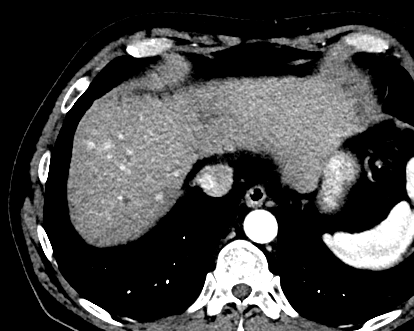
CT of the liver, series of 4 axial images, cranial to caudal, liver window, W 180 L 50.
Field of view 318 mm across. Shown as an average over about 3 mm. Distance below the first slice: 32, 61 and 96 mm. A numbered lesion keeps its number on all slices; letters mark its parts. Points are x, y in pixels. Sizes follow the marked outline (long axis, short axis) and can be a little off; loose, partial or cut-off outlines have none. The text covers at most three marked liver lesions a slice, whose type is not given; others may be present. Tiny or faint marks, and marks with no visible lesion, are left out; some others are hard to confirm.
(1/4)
(1) Hypoattenuating focal lesion in the right lobe, about 6 mm. At this size it is too small to characterize. It lies at (126, 199).
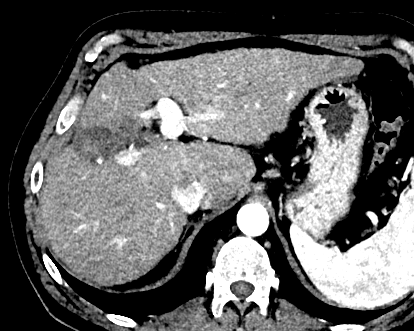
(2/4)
(2) A hypoattenuating lesion is seen in the right lobe. It is hypoattenuating to the liver parenchyma by about 25 HU (35 versus 60 HU). Location on the image: (95, 143).
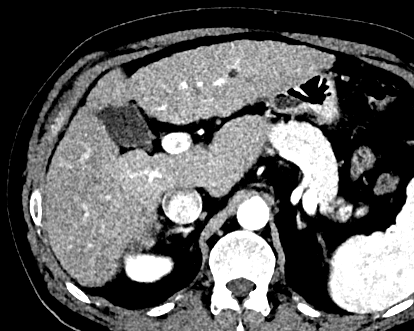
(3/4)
(3) There is a hypoattenuating lesion in the left liver lobe, measuring about 7 mm. At this size it is too small to characterize. Position: (233, 73).
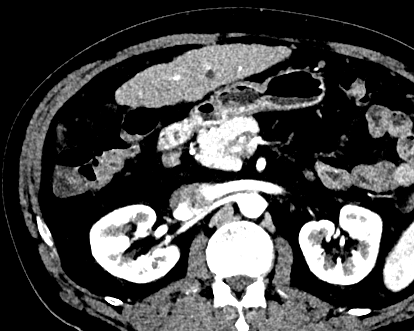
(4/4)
(4) A hypoattenuating focal lesion is seen in the left lobe; it measures about 7 mm on this slice. It is too small to characterize. It lies at (210, 74).
Summary: These slices show four marked liver lesions in both lobes.